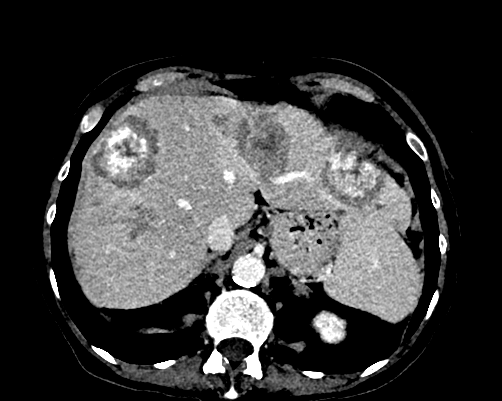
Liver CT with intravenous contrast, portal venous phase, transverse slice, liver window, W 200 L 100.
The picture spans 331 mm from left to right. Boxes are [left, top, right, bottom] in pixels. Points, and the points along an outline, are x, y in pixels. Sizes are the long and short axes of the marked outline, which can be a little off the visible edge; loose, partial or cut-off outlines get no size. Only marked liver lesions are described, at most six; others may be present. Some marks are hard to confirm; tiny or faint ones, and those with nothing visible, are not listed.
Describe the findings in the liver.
This slice shows at least four marked areas, which belong to at least three liver lesions. (1) 6.1 x 3.6 cm hypoattenuating lesion in the left hepatic lobe, within [212, 109, 289, 184]. (2a) Round heterogeneously enhancing part, 4.9 x 4.1 cm, in the liver, within [90, 116, 158, 187]. (3) Heterogeneously enhancing mass lesion, in the left hepatic lobe, subcapsular, at (356, 175). (2b) Oval hypoattenuating part, 2.3 x 1.6 cm, mainly in the right lobe, within [127, 207, 154, 239].
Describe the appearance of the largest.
Lesion 1's attenuation is about 95 HU; the adjacent liver is about 130 HU. It shows heterogeneous contrast enhancement, from about 70 to 125 HU.